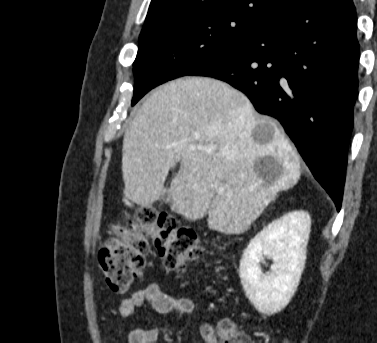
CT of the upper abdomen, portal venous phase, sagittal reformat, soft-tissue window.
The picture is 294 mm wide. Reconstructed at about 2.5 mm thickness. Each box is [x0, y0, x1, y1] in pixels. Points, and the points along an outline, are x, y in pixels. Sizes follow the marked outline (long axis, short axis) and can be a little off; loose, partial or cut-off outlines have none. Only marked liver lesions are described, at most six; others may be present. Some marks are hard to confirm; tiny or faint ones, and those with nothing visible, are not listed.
This plane shows two marked areas that join into one lesion outside it. (1a) 2.4 x 2.4 cm round hypoattenuating part in the right hepatic lobe, toward the back, outline 264,155 272,155 273,157 278,159 283,168 282,174 271,184 265,184 264,181 257,175 257,173 254,170 254,164 256,160 263,157. (1b) Hypoattenuating, poorly enhancing part, 1.9 x 1.7 cm, in the right liver lobe, posteriorly, outline 261,122 268,122 271,124 274,131 272,139 269,143 266,144 257,143 252,136 252,131 257,124. Part 1a measures about 35 HU against about 120 HU in the liver around it. Its margin is well defined.